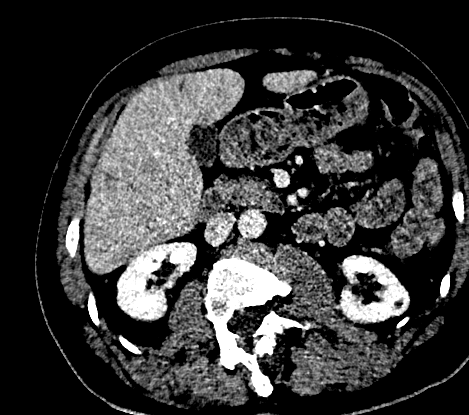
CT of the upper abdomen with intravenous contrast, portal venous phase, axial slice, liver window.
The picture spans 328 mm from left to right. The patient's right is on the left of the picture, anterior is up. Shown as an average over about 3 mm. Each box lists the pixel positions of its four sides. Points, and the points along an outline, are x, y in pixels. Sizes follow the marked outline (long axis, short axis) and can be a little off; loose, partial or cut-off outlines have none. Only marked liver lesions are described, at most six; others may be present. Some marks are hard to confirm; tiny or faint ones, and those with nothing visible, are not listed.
Findings: At least two marked liver lesions are seen on this slice. (1) Lesion, mostly in the right hepatic lobe, at (109, 181). (2) 6 by 4 mm hypoattenuating lesion in the left lobe, within left=179, top=81, right=184, bottom=89. Lesion 2 is too small to characterize.
Summary: Multiple liver lesions in both lobes.